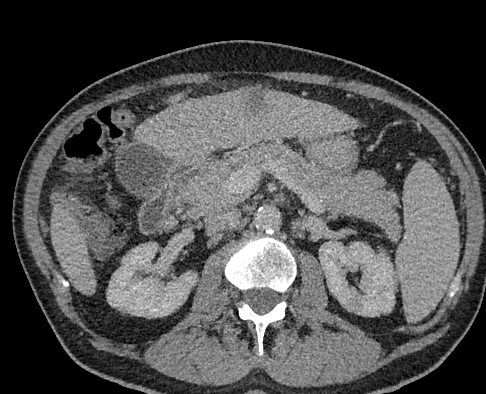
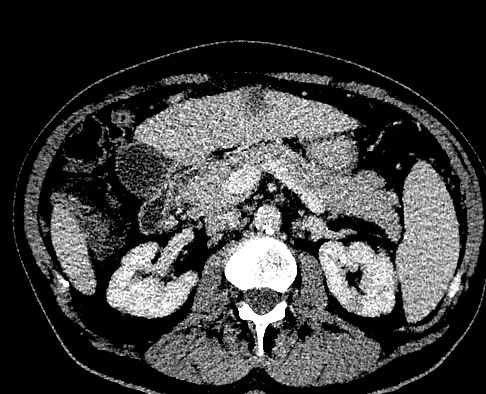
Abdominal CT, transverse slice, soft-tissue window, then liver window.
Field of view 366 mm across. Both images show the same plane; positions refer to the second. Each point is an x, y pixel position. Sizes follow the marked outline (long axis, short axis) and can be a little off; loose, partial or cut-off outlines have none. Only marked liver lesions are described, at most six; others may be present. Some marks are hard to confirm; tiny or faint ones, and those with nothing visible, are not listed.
There is a hypoattenuating lesion in the left hepatic lobe. This slice passes near its lower end. It measures about 40 HU against about 80 HU in the liver around it. Location on the image: (255, 103).